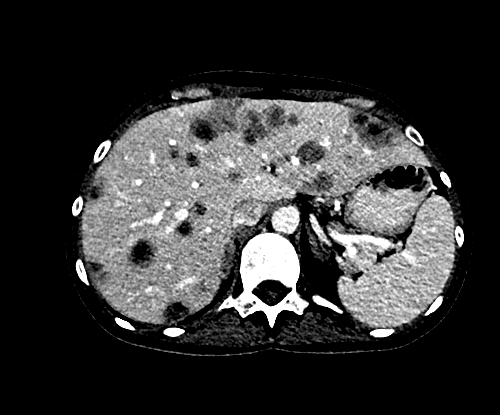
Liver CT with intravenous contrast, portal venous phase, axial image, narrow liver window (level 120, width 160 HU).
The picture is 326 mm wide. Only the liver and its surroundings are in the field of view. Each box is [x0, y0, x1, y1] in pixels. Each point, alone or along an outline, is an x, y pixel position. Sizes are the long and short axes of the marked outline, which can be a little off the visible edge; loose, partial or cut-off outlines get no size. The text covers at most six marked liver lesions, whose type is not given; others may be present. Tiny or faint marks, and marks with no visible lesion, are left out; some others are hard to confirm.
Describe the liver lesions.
There are 12 marked areas on this slice; they are parts of 11 liver lesions. (1a) Large lobulated hypoattenuating part, mainly in the left lobe, at (261, 121). This slice passes near its upper end. (2) Ovoid hypoattenuating lesion, 3.4 x 2.3 cm, in the left lobe, within [349, 111, 395, 149]. (3) 1.9 x 1.6 cm rounded hypoattenuating, poorly enhancing lesion in the right hepatic lobe, within [129, 239, 153, 266]. (4) Hypoattenuating lesion, 1.9 x 1.5 cm, in the left liver lobe, within [297, 141, 325, 163]. (5) 1.6 x 1.4 cm rounded hypoattenuating, poorly enhancing focal lesion in the right liver lobe, posteriorly, within [164, 302, 187, 322]. (6) 1.4 x 1.4 cm rounded hypoattenuating lesion in the liver, within [313, 171, 333, 191].
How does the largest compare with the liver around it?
Part 1a measures about 95 HU against about 145 HU in the liver around it. It shows heterogeneous contrast enhancement, from about 45 to 135 HU. It could be a cluster of lesions or two adjacent lesions that have merged.